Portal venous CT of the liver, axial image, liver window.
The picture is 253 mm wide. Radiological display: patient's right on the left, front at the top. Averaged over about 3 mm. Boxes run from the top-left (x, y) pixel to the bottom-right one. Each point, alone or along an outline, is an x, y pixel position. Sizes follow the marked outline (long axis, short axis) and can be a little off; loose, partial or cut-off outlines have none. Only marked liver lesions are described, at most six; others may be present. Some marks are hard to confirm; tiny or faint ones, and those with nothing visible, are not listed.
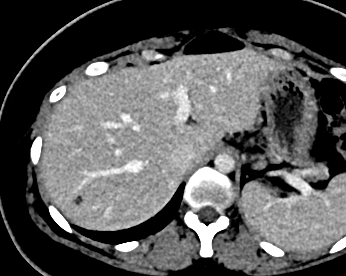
There is a hypoattenuating lesion in the right hepatic lobe, posteriorly, measuring about 7 mm. It is too small to characterize. Outline: 77,196 80,196 82,199 79,204 76,204 73,201.